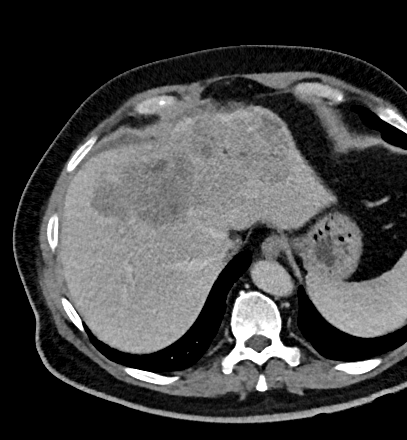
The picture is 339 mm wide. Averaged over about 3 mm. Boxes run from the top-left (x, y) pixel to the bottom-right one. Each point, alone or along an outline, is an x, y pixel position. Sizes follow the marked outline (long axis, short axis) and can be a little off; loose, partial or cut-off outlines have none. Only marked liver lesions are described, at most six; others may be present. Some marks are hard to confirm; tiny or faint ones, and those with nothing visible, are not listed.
Liver CT, portal venous phase, axial slice, soft-tissue window, W 360 L 60.
Description: Hypoattenuating mass in the liver, about 17.5 x 7.4 cm. Its attenuation is about 70 HU; the adjacent liver is about 95 HU. Position: (91, 112) to (293, 226).
IMPRESSION: Hypoattenuating mass in the liver, up to 17.5 cm here.